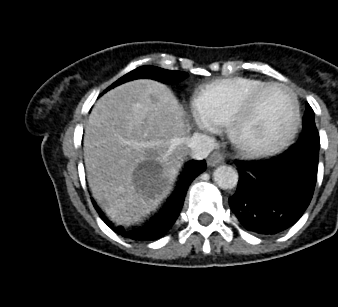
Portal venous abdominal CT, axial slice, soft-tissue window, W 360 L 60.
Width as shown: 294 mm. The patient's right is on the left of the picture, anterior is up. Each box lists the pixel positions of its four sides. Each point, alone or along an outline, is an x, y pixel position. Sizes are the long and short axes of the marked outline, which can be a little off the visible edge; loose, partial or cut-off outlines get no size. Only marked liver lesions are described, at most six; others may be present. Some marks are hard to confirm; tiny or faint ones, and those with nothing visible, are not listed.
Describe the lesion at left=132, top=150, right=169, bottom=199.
Poorly enhancing, hypoattenuating lesion mostly in the right hepatic lobe, about 44 x 33 mm. It is hypoattenuating to the liver parenchyma by about 50 HU (35 versus 85 HU).
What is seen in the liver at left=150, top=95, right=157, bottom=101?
Hypoattenuating lesion in the liver, about 8 x 6 mm.